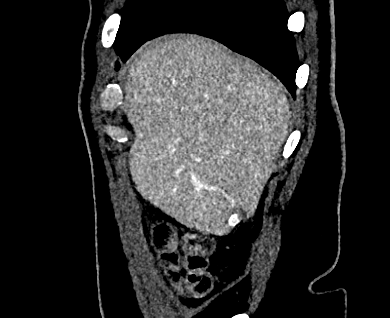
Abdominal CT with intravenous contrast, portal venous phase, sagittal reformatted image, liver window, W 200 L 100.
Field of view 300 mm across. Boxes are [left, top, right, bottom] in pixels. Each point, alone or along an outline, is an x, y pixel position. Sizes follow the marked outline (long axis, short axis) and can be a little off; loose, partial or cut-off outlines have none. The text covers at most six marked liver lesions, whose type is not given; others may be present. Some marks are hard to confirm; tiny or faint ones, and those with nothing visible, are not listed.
Findings: This plane shows an oval hyperattenuating lesion in the right lobe, about 1.7 x 1.2 cm. Its attenuation is about 155 HU; the adjacent liver is about 115 HU. It lies within [227, 209, 246, 225].
Summary: Oval hyperattenuating lesion in the right lobe, 1.7 cm on this plane.